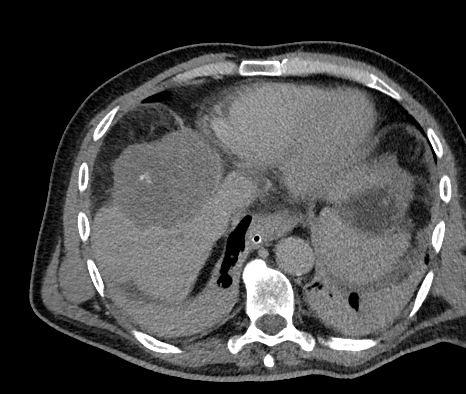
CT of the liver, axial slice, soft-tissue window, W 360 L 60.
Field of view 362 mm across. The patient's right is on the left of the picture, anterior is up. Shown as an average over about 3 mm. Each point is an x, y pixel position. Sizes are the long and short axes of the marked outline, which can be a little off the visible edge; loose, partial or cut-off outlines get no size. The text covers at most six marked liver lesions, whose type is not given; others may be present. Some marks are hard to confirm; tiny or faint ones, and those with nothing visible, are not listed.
{"findings": "This slice shows a hypoattenuating mass mostly in the right hepatic lobe, about 8.7 x 6.8 cm.", "appearance": "Its attenuation is about 40 HU; the adjacent liver is about 70 HU.", "impression": "Hypoattenuating mass mostly in the right hepatic lobe, 8.7 cm on this slice."}